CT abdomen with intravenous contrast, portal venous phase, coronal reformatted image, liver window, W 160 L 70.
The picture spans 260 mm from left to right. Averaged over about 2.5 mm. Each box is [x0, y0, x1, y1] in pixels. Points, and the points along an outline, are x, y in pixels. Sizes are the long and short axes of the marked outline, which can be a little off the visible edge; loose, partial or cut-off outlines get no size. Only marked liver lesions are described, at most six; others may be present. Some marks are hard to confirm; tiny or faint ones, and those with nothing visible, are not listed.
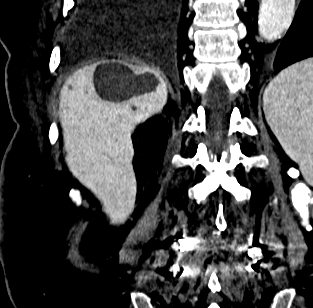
- Findings: This plane shows three marked liver lesions. (1) Hypoattenuating mass, 54 by 34 mm, in the right hepatic lobe, outline 109,61 117,61 118,63 127,65 135,73 144,72 153,73 157,78 158,83 152,91 132,95 131,97 120,101 119,103 115,103 114,101 103,99 96,91 94,83 94,72 98,65 108,63. (2) Hypoattenuating focal lesion, 5 mm, in the right lobe, outline 132,106 135,106 136,109 133,110 131,107. (3) 4 mm hypoattenuating focal lesion in the right lobe, outline 68,86 71,86 71,88 68,88. At this size, lesions 2 and 3 are too small to characterize.
- Appearance: Lesion 1's attenuation is about 25 HU; the adjacent liver is about 100 HU. It is well circumscribed.
- Impression: Three liver lesions in the right lobe, the largest 5.4 cm on this plane. All are hypoattenuating to the liver.